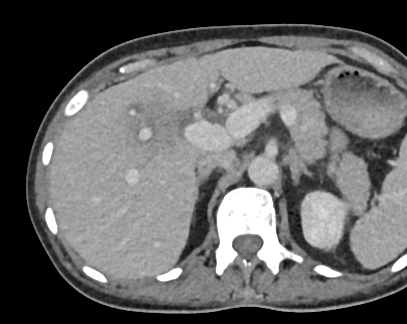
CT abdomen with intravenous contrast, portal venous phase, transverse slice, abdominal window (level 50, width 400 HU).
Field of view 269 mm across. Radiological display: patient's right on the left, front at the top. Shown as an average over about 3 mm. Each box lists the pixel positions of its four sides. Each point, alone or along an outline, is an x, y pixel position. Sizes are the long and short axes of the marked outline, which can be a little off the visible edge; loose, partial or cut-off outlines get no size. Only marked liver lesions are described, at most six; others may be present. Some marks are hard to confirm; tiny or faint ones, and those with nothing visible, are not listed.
On this image: Hypoattenuating mass in the liver. It is larger on the slices above. It is hypoattenuating to the liver parenchyma by about 25 HU (70 versus 95 HU). It may consist of adjoining lesions. It lies at (155, 112).
Conclusion: Hypoattenuating mass in the liver on this slice.